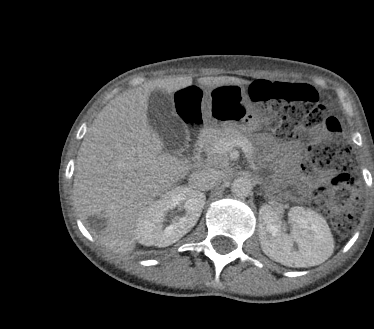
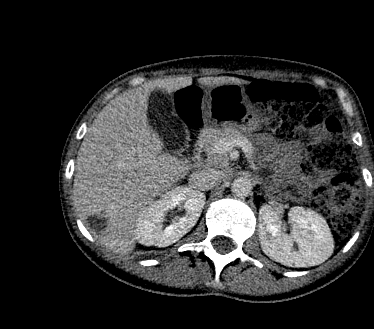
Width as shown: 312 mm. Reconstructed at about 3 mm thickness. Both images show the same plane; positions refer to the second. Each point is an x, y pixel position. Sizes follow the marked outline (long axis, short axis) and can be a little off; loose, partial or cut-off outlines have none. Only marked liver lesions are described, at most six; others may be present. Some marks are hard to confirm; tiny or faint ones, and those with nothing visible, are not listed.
CT abdomen, axial slice, soft-tissue window, then liver window.
On this image: This slice shows a hypoattenuating focal lesion in the right lobe, toward the back. It is hypoattenuating to the liver parenchyma by about 55 HU (35 versus 90 HU). Location on the image: (96, 224).
Impression: Hypoattenuating focal lesion in the right lobe.